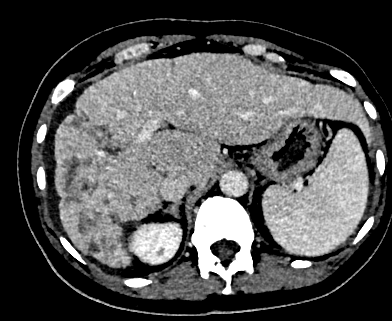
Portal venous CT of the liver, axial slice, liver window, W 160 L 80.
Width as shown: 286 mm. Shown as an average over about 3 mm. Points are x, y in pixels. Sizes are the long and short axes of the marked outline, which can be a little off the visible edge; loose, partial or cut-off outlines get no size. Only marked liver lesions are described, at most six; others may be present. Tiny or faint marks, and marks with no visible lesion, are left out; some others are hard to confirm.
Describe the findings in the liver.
This slice shows at least eight marked areas, which belong to at least seven liver lesions. (1a) Lobulated hypoattenuating part in the right liver lobe, at (74, 183). (1b) Lobulated hypoattenuating part in the right lobe, at (102, 134). (2) Hypoattenuating lesion, in the right liver lobe, posteriorly, at (85, 223). (3) Hypoattenuating lesion in the right hepatic lobe, at (80, 120). (4) 9 mm hypoattenuating lesion in the right hepatic lobe, posteriorly, at (94, 247). (5) Hypoattenuating lesion in the right hepatic lobe, at (134, 201). It is larger on the slices above.
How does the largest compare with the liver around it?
Part 1a measures about 75 HU against about 100 HU in the liver around it. It may consist of adjoining lesions.